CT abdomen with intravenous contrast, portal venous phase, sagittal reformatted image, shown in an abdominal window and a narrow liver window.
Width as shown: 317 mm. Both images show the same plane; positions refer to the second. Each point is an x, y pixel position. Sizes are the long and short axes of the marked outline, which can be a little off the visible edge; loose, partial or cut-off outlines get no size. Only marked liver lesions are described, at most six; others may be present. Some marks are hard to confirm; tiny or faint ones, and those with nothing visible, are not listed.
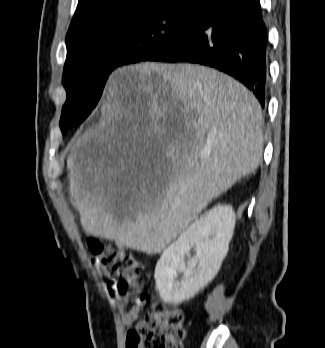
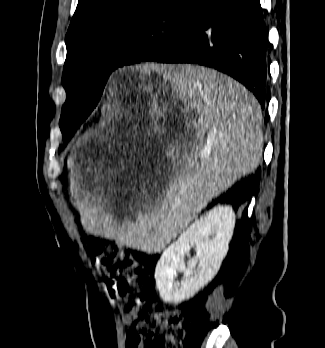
Description: Large hypoattenuating, poorly enhancing lesion mainly in the right lobe, abutting the liver capsule. Its attenuation is about 35 HU; the adjacent liver is about 85 HU. Location on the image: (146, 134).
IMPRESSION: Large hypoattenuating, poorly enhancing lesion mainly in the right lobe on this plane.